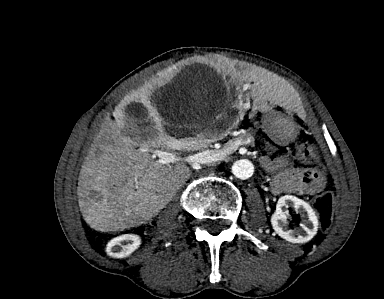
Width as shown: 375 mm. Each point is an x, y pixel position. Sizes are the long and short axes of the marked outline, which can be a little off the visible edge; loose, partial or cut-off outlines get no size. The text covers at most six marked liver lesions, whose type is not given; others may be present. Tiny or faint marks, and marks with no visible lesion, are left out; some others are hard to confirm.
Portal venous abdominal CT, transverse slice, liver window, W 180 L 90.
Three marked liver lesions are seen on this slice. (1) Round poorly enhancing, hypoattenuating mass lesion, 88 x 76 mm, mostly in the left hepatic lobe, at (198, 100). (2) Hypoattenuating mass, 45 x 34 mm, mainly in the right lobe, at (137, 124). (3) 15 x 11 mm hypoattenuating lesion in the right hepatic lobe, at (96, 196). Lesion 1 is hypoattenuating to the liver parenchyma by about 55 HU (40 versus 95 HU).